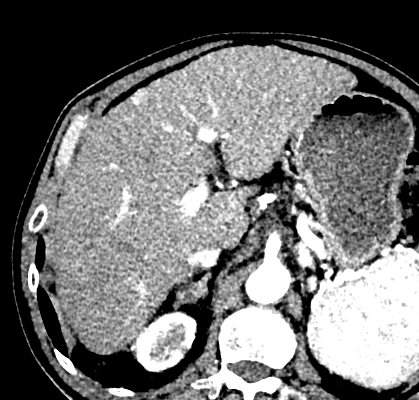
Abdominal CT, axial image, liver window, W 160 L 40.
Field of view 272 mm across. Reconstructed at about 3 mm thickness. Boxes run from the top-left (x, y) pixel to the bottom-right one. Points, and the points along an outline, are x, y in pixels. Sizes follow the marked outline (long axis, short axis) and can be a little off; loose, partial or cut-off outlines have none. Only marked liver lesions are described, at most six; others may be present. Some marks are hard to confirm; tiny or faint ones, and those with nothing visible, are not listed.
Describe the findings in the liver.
This slice shows an oval hyperattenuating lesion in the liver, about 13 by 8 mm.
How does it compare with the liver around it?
It measures about 100 HU against about 60 HU in the liver around it.
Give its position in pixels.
Its outline runs through 140,89 145,89 148,94 143,101 135,104 131,101 131,96.